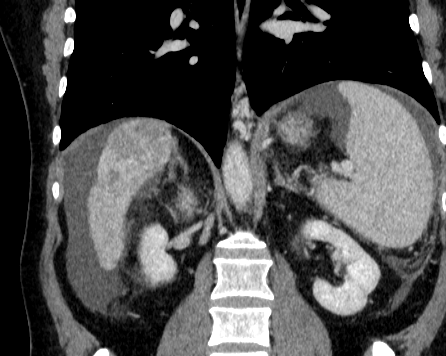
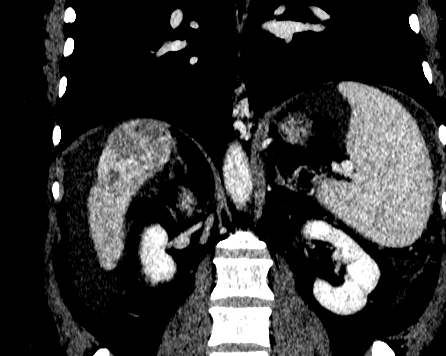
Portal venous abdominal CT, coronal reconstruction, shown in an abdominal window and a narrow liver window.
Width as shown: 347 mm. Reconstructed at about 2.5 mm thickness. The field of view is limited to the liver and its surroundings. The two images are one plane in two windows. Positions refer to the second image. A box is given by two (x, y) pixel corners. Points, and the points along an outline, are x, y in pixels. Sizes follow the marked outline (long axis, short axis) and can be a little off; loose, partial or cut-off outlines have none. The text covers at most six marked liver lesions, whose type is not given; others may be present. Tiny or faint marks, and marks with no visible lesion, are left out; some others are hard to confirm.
There is a large hypoattenuating lesion in the right liver lobe, subcapsular. Its attenuation is about 90 HU; the adjacent liver is about 110 HU. It shows heterogeneous contrast enhancement, from about 65 to 125 HU. It lies at (134, 149).